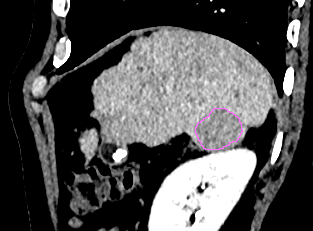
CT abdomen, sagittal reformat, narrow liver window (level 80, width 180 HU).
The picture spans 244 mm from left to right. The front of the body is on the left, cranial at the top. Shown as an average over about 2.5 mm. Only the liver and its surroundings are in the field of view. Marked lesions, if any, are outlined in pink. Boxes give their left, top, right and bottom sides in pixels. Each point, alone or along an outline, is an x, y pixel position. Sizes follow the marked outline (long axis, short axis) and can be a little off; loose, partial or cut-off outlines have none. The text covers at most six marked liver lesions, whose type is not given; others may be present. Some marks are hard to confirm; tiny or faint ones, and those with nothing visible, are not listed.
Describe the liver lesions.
This plane shows a round hypoattenuating mass lesion in the right lobe, toward the back, about 35 x 31 mm.
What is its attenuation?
It measures about 100 HU against about 120 HU in the liver around it.